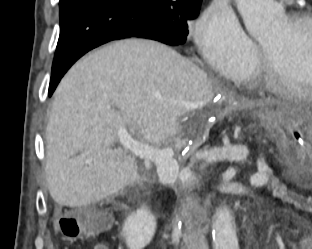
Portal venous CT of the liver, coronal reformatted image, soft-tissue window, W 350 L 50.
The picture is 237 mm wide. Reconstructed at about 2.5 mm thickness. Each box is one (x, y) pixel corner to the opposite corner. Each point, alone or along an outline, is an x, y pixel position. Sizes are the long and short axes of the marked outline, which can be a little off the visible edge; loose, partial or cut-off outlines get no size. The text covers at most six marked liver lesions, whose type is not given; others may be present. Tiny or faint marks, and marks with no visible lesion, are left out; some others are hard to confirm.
Findings: No liver lesion is outlined on this plane. The liver measures about 105 HU.